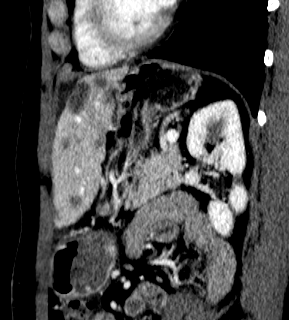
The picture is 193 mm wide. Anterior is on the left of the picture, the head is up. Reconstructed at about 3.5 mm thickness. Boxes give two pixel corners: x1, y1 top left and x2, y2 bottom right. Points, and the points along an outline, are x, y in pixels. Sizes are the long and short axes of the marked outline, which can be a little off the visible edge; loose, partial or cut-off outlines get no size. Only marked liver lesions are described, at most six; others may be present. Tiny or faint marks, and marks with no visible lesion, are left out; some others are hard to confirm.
Portal venous abdominal CT, sagittal reconstruction, liver window.
FINDINGS: Four marked liver lesions are seen on this plane. (1) 21 x 9 mm poorly enhancing, hypoattenuating focal lesion in the left liver lobe, outline 80,82 86,82 89,88 85,94 85,98 81,101 81,107 74,111 70,107 70,100 74,90 77,89 77,84. (2) 9 mm hypoattenuating lesion in the left hepatic lobe, outline 71,196 78,196 81,199 79,206 72,206 70,203. (3) 8 x 6 mm hypoattenuating lesion in the left lobe, outline 95,78 104,78 101,84 103,86 98,86 98,83 94,83 97,81. (4) Hypoattenuating lesion in the left liver lobe, at (65, 144). Only its margin lies in this plane. Lesion 1's attenuation is about 50 HU; the adjacent liver is about 120 HU.
Summary: Four liver lesions in the left lobe, the largest 2.1 cm on this plane. All are hypoattenuating to the liver.